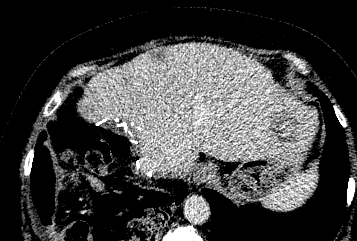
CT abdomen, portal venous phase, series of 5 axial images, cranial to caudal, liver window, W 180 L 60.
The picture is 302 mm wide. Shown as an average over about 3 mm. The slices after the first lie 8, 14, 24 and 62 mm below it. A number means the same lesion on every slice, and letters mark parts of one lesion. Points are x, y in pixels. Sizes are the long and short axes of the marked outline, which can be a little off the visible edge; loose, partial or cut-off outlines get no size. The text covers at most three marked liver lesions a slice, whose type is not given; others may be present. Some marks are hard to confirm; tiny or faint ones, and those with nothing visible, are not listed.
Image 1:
This slice shows three marked liver lesions. (1) 2.7 x 2.2 cm hypoattenuating lesion in the liver, at (282, 126). (2) 1.4 x 1.2 cm rounded hypoattenuating, poorly enhancing lesion in the liver, at (159, 54). (3) Hypoattenuating lesion, in the liver, at (126, 80). It is larger on the slices below. Lesion 1's attenuation is about 70 HU; the adjacent liver is about 90 HU.
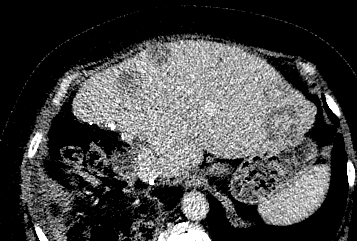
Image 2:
At least three marked liver lesions are seen on this slice. (1) 3.5 x 3.4 cm hypoattenuating mass in the liver, at (280, 125). (3) 2.4 x 2.2 cm rounded hypoattenuating lesion in the liver, at (129, 82). (2) Hypoattenuating, poorly enhancing lesion, 2.0 x 1.9 cm, in the liver, at (159, 53). Lesion 1 measures about 60 HU against about 80 HU in the liver around it.
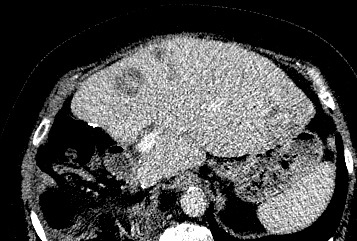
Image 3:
Three marked liver lesions are seen on this slice. (1) Faintly hypoattenuating mass lesion, in the liver, at (278, 128). (3) Hypoattenuating lesion, 2.8 x 2.6 cm, in the liver, at (128, 82). (2) 1.4 x 1.2 cm round hypoattenuating, poorly enhancing lesion in the liver, at (159, 53). Lesion 1 is hypoattenuating to the liver parenchyma by about 15 HU (75 versus 90 HU).
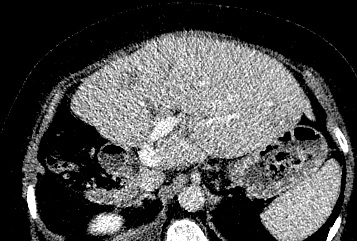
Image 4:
(3) There is a hypoattenuating lesion in the liver. It measures about 70 HU against about 95 HU in the liver around it. It lies at (129, 79).
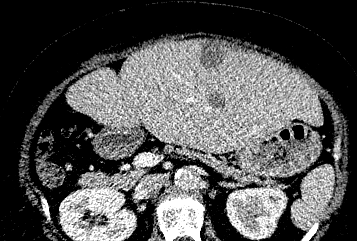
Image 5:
This slice shows two marked liver lesions. (4) Rounded poorly enhancing, hypoattenuating focal lesion, 2.6 x 2.4 cm, in the liver, at (211, 54). (5) 1.6 x 1.4 cm round hypoattenuating, poorly enhancing lesion in the liver, at (216, 100). Lesion 4 measures about 50 HU against about 90 HU in the liver around it.
IMPRESSION: These slices show five marked liver lesions.